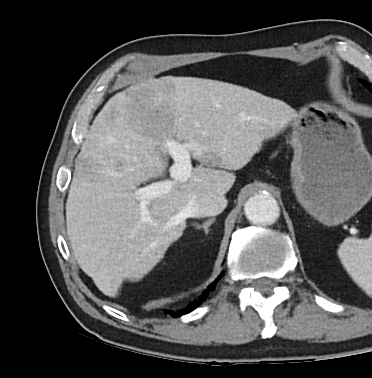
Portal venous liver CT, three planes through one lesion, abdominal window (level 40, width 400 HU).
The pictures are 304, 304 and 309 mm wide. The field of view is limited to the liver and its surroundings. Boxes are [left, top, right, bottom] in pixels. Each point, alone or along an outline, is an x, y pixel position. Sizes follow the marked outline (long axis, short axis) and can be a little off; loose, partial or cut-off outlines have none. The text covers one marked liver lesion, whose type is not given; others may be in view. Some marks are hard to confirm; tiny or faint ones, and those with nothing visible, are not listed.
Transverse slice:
A hypoattenuating lesion is seen in the liver; it measures about 14 x 11 mm on this slice. Its attenuation is about 80 HU; the adjacent liver is about 110 HU. Location on the image: [203, 152, 219, 165].
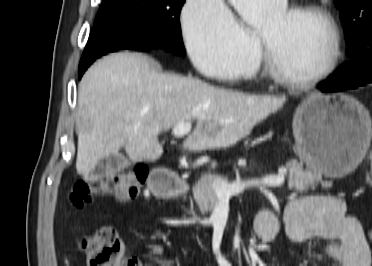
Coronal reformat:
16 x 14 mm. Location on the image: [203, 119, 219, 137].
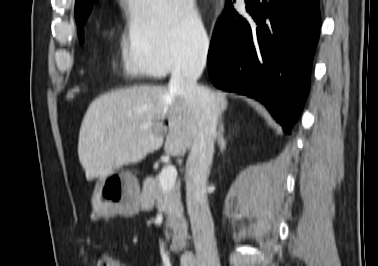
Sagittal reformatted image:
16 x 11 mm. Position: [152, 119, 165, 137].
IMPRESSION: The lesion has a longest axial diameter of 14 mm over all slices, spans 15 mm from top to bottom and holds about 1.2 mL.